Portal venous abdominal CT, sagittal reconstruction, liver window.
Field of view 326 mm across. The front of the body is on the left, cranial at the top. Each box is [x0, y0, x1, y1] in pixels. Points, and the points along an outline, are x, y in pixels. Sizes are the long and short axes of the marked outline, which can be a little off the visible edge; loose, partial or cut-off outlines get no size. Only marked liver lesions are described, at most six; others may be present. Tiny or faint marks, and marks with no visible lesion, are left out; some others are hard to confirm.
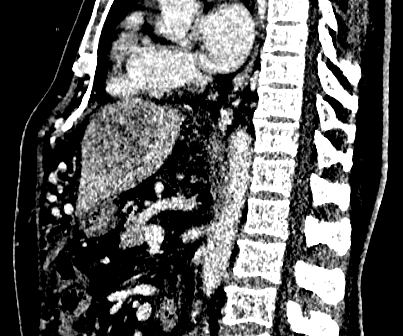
On this image: Hypoattenuating mass lesion in the left hepatic lobe, about 70 by 54 mm. Its attenuation is about 75 HU; the adjacent liver is about 100 HU. It shows heterogeneous contrast enhancement, from about 40 to 105 HU. Its bounding box is [83, 103, 156, 180].
Conclusion: Hypoattenuating mass lesion in the left hepatic lobe, 7.0 cm on this plane.